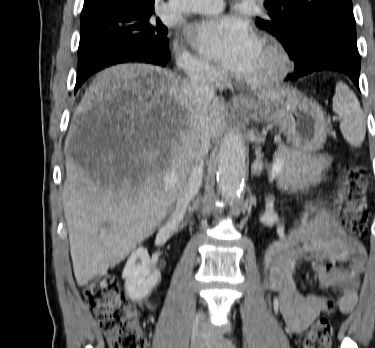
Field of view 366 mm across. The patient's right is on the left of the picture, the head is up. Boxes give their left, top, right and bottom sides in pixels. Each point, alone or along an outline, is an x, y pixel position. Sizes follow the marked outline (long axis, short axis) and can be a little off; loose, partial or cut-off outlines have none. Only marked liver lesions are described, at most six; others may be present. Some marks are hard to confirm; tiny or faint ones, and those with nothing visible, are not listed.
CT of the upper abdomen with intravenous contrast, portal venous phase, coronal reformatted image, abdominal window (level 60, width 360 HU).
This plane shows a large hypoattenuating, poorly enhancing mass lesion in the right hepatic lobe. It measures about 40 HU against about 90 HU in the liver around it. Position: (129, 135).